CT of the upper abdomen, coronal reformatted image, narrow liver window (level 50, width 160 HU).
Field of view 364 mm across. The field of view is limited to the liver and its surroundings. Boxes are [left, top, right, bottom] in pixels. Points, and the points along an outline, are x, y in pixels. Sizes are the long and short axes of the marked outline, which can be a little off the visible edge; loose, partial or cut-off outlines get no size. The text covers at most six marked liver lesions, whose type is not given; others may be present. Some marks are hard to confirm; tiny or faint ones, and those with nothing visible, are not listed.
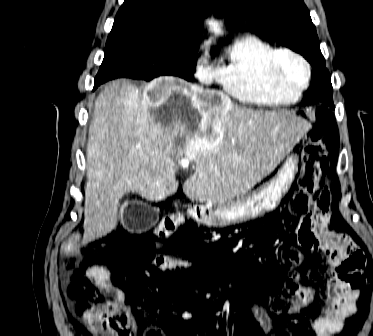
Findings: A large hypoattenuating mass lesion is seen mostly in the left hepatic lobe. Its attenuation is about 60 HU; the adjacent liver is about 80 HU. It is heterogeneous, ranging from about 25 to 105 HU. Its outline is notched, as when neighboring lesions touch. Position: (172, 107).
Conclusion: Large hypoattenuating mass lesion mostly in the left hepatic lobe on this plane.